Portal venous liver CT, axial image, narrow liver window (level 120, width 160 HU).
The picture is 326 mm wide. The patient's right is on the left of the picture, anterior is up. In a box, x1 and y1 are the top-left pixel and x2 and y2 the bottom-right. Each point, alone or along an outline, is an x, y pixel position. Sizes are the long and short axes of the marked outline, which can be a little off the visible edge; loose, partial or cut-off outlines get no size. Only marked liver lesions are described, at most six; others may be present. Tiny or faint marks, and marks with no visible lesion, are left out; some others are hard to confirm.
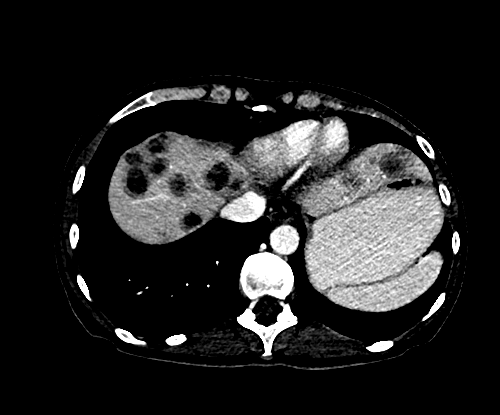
Description: Six focal liver lesions are marked on this slice. (1) Hypoattenuating mass lesion mainly in the right lobe, abutting the liver capsule, at (149, 161). (2) Oval hypoattenuating lesion, 2.7 x 2.0 cm, in the liver, within x1=204 y1=163 x2=244 y2=196. (3) Hypoattenuating lesion, 2.2 x 1.8 cm, in the left lobe, within x1=377 y1=149 x2=409 y2=178. (4) 1.6 x 1.4 cm hypoattenuating focal lesion in the right liver lobe, within x1=168 y1=174 x2=190 y2=197. (5) 1.4 x 1.2 cm hypoattenuating lesion in the left lobe, within x1=340 y1=170 x2=361 y2=188. (6) Hypoattenuating lesion, 1.3 x 1.1 cm, in the right lobe, subcapsular, within x1=182 y1=212 x2=201 y2=229. Lesion 1 measures about 60 HU against about 130 HU in the liver around it. It enhances only in part.
Conclusion: Multiple liver lesions in both lobes. All are hypoattenuating to the liver.